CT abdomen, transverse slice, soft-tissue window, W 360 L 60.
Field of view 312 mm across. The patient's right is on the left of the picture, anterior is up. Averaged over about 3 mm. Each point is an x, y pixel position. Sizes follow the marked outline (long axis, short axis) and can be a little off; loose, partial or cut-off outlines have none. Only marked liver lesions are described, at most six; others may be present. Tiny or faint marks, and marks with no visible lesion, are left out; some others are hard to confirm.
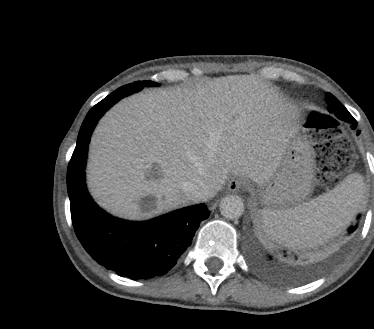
On this image: Two focal liver lesions are marked on this slice. (1) 18 by 15 mm round hypoattenuating lesion in the right hepatic lobe, at (149, 203). (2) 18 by 15 mm round hypoattenuating focal lesion in the liver, at (154, 172). Lesion 1's attenuation is about 25 HU; the adjacent liver is about 85 HU. It is well circumscribed.
IMPRESSION: Two liver lesions, the largest 1.8 cm on this slice.